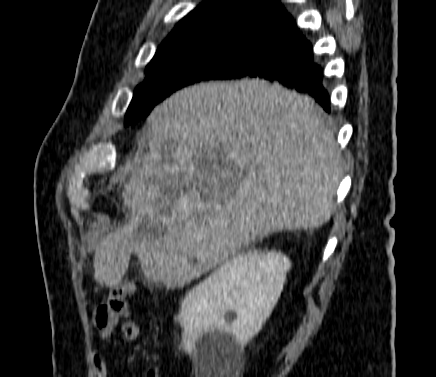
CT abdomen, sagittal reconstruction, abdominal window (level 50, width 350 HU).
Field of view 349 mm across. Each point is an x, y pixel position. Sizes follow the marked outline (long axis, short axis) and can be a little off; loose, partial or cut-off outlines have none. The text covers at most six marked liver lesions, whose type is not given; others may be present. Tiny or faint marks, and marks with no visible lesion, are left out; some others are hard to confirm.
FINDINGS: This plane shows three marked areas, which belong to two liver lesions. (1a) Large hypoattenuating part in the right liver lobe, at (216, 177). (1b) Ovoid hypoattenuating part, 28 by 22 mm, in the right hepatic lobe, at (147, 230). (2) Hypoattenuating focal lesion in the right liver lobe, at (192, 260). Part 1a is hypoattenuating to the liver parenchyma by about 30 HU (30 versus 60 HU). Its outline is notched, as when neighboring lesions touch.
IMPRESSION: Multiple liver lesions in the right lobe. All are hypoattenuating to the liver.